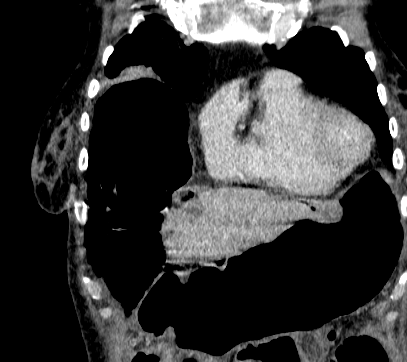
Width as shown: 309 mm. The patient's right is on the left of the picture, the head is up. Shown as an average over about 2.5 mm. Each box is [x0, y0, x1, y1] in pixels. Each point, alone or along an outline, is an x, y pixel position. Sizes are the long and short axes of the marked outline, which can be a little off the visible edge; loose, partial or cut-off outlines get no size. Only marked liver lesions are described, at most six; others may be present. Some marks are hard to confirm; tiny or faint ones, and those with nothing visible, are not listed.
CT abdomen, coronal reconstruction, narrow liver window (level 50, width 200 HU).
Description: Hypoattenuating lesion in the liver, about 8 by 6 mm. At this size it is too small to characterize. Outline: 192,209 198,209 200,214 197,216 192,215.
Impression: Hypoattenuating lesion in the liver, up to 8 mm here.